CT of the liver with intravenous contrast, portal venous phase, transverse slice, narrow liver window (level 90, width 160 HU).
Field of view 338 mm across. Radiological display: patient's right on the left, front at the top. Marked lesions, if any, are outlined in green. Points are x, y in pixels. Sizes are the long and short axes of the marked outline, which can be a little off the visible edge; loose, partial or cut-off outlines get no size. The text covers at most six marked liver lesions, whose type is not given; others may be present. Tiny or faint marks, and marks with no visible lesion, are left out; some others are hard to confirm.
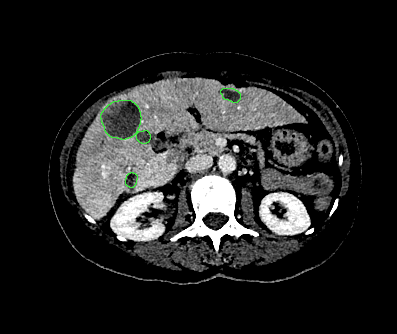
{"findings": "This slice shows four marked areas, which belong to three liver lesions. (1a) Poorly enhancing, hypoattenuating part, 34 x 33 mm, in the right lobe, anteriorly, at (121, 119). (2) Ovoid hypoattenuating focal lesion, 17 x 9 mm, in the left liver lobe, at (230, 94). (1b) 11 x 10 mm rounded hypoattenuating, poorly enhancing part in the right hepatic lobe, at (143, 137). (3) 12 x 9 mm ovoid hypoattenuating lesion in the right lobe, at (131, 178).", "appearance": "Part 1a's attenuation is about 45 HU; the adjacent liver is about 100 HU.", "impression": "Multiple liver lesions in both lobes, up to 3.4 cm here. All are hypoattenuating to the liver."}